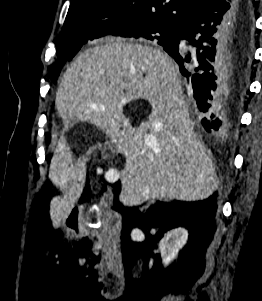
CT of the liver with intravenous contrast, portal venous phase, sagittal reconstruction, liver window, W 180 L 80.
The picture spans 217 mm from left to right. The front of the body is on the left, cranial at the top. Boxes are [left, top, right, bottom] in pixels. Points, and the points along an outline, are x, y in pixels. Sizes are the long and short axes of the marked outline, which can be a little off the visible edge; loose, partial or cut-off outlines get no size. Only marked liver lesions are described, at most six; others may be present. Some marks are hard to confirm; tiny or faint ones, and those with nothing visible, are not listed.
On this image: This plane shows at least three marked liver lesions. (1) Lobulated hypoattenuating lesion, 38 by 31 mm overall, in the liver, outline 77,122 87,122 94,124 95,126 99,126 101,130 104,131 109,138 105,142 99,142 98,144 90,146 88,148 88,151 80,155 79,159 71,159 69,143 64,138 65,136 64,134 72,123. (2) 24 by 22 mm rounded hypoattenuating focal lesion in the liver, outline 136,99 146,100 150,106 150,112 144,121 142,121 138,125 132,125 124,115 123,107 127,102. (3) Hypoattenuating lesion, 14 by 11 mm, in the liver, outline 116,153 122,154 125,159 123,168 121,169 116,168 113,164 112,158 113,155. Lesion 1 is hypoattenuating to the liver parenchyma by about 70 HU (15 versus 85 HU). It could be a cluster of lesions or two adjacent lesions that have merged. It is well circumscribed.
Impression: Multiple liver lesions, up to 3.8 cm here. All are hypoattenuating to the liver.